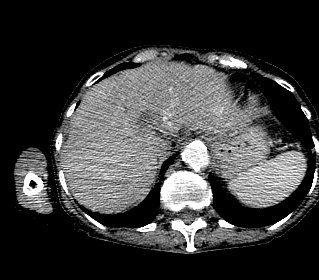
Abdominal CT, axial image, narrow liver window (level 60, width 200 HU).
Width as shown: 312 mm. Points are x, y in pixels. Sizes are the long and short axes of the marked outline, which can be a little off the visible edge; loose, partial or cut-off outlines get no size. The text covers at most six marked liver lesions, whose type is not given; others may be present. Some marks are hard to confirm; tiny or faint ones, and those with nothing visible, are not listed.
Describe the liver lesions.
This slice shows a hypoattenuating lesion in the liver.
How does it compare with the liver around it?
Its attenuation is about 50 HU; the adjacent liver is about 75 HU.
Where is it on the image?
It lies at (146, 120).